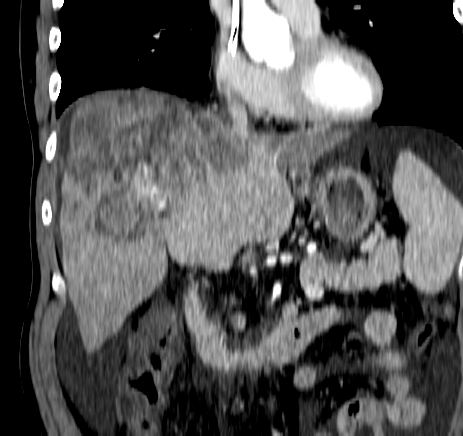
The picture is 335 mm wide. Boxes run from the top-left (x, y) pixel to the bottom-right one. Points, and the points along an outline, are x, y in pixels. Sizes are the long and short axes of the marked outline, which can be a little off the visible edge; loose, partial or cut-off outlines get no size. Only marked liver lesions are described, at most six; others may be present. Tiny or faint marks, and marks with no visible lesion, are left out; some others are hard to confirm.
CT of the upper abdomen, coronal reconstruction, liver window.
Large hypoattenuating mass lesion mainly in the right lobe. Its attenuation is about 55 HU; the adjacent liver is about 80 HU. Its outline is notched, as when neighboring lesions touch. Location on the image: (180, 143).